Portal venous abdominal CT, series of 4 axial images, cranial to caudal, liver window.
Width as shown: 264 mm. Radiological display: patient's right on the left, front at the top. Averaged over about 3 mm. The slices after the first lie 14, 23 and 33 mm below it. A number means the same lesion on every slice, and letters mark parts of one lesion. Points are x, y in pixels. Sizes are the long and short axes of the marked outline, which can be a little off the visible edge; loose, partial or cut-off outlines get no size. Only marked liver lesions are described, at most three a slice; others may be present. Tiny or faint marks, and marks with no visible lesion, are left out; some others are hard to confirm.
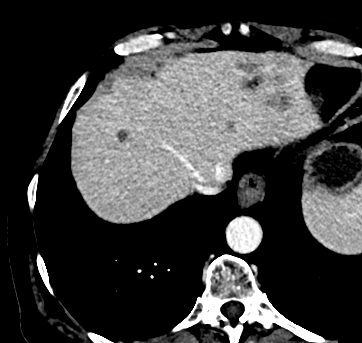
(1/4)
Five marked liver lesions are seen on this slice. (1) Hypoattenuating lesion, 2.6 x 1.9 cm, in the left lobe, at (251, 66). (2) Hypoattenuating lesion, 1.8 x 1.6 cm, in the left hepatic lobe, at (280, 100). (3) 0.9 cm hypoattenuating focal lesion in the liver, at (122, 135). At this size, lesion 3 is too small to characterize. Lesion 1 measures about 75 HU against about 105 HU in the liver around it. It is partially enhancing, ranging from about 35 to 100 HU.
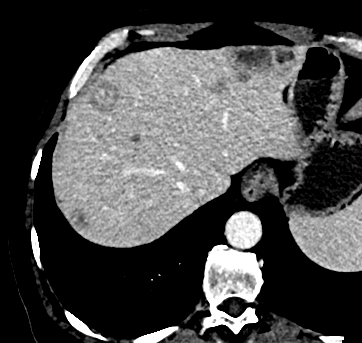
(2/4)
Five marked liver lesions are seen on this slice. (1) 4.6 x 2.6 cm hypoattenuating lesion in the left lobe, abutting the liver capsule, at (248, 63). (4) 2.4 x 2.3 cm round slightly hypoattenuating lesion mostly in the right hepatic lobe, at (104, 96). (5) Hypoattenuating lesion in the left liver lobe, at (220, 86). Lesion 1's attenuation is about 60 HU; the adjacent liver is about 100 HU. It enhances only in part, measuring from about 35 to 95 HU.
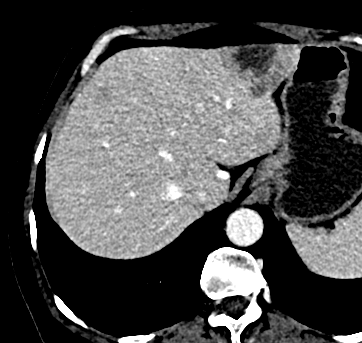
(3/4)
(1) Round hypoattenuating mass lesion in the left hepatic lobe, subcapsular, about 4.1 x 3.4 cm. Its attenuation is about 55 HU; the adjacent liver is about 100 HU. It enhances only in part, measuring from about 20 to 90 HU.
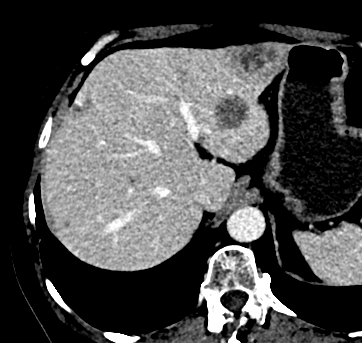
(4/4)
Three marked liver lesions are seen on this slice. (1) Hypoattenuating lesion, 3.6 x 2.6 cm, in the left hepatic lobe, abutting the liver capsule, at (258, 59). (6) 2.7 x 2.3 cm rounded hypoattenuating, poorly enhancing lesion in the left hepatic lobe, at (231, 112). (7) Hypoattenuating lesion, in the right hepatic lobe, toward the front, at (86, 104). Lesion 1's attenuation is about 65 HU; the adjacent liver is about 100 HU.
IMPRESSION: The scan holds more than 15 marked liver lesions in both lobes. The largest spans 48 mm transverse, 39 mm anteroposterior and 55 mm craniocaudal, volume about 33 mL.